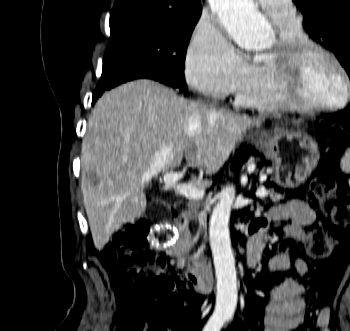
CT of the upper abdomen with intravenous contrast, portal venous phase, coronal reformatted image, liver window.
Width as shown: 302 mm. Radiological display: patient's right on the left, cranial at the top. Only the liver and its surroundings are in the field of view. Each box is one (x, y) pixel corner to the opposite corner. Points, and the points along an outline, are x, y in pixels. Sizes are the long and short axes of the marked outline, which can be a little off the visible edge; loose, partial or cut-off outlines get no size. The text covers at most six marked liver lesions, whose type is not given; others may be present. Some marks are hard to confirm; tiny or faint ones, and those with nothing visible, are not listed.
A hypoattenuating lesion is seen in the right hepatic lobe; it measures about 14 by 12 mm on this plane. Its attenuation is about 85 HU; the adjacent liver is about 115 HU. Its outline runs through 87,171 96,171 99,178 99,182 97,184 88,184 86,182 85,174 87,173.